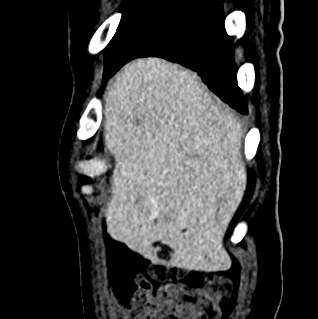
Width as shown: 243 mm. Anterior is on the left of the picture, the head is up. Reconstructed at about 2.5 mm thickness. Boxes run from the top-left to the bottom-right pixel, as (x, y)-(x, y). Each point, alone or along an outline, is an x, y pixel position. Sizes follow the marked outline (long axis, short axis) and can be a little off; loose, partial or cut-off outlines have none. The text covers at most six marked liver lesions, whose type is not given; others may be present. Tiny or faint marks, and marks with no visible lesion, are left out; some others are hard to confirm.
Liver CT, portal venous phase, sagittal reconstruction, narrow liver window (level 80, width 150 HU).
- Findings: Oval hypoattenuating lesion in the right hepatic lobe, about 19 by 13 mm.
- Appearance: It measures about 20 HU against about 100 HU in the liver around it. It is well circumscribed.
- Position: (153, 242) (160, 242) (170, 247) (172, 249) (171, 258) (169, 260) (162, 260) (157, 258) (156, 249) (152, 246).
- Impression: Oval hypoattenuating lesion in the right hepatic lobe, 1.9 cm on this plane.